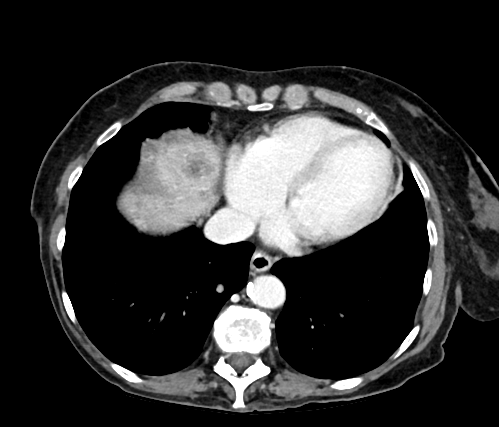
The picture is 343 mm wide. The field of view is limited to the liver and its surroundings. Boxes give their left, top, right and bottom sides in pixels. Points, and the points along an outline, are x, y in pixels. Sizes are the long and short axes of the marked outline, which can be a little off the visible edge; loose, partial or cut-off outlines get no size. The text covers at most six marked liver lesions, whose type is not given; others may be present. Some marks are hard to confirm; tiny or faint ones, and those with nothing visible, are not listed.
CT abdomen, transverse slice, abdominal window (level 50, width 350 HU).
On this image: Two focal liver lesions are marked on this slice. (1) Hypoattenuating focal lesion mostly in the left hepatic lobe, at (194, 165). This slice passes near its upper end. (2) 6 mm hypoattenuating focal lesion in the liver, within left=199, top=191, right=207, bottom=198. At this size, lesion 2 is too small to characterize. Lesion 1 is hypoattenuating to the liver parenchyma by about 40 HU (85 versus 125 HU). Its attenuation is heterogeneous, from about 50 to 110 HU.
Conclusion: Multiple liver lesions.